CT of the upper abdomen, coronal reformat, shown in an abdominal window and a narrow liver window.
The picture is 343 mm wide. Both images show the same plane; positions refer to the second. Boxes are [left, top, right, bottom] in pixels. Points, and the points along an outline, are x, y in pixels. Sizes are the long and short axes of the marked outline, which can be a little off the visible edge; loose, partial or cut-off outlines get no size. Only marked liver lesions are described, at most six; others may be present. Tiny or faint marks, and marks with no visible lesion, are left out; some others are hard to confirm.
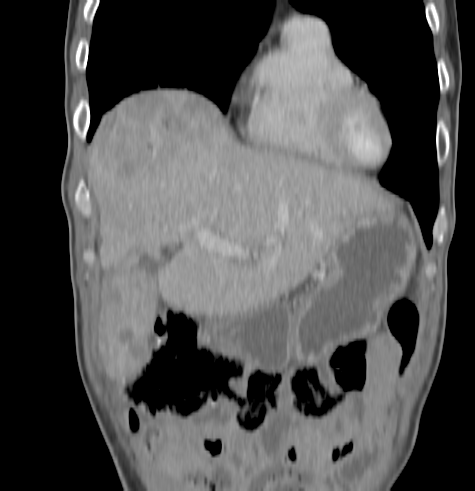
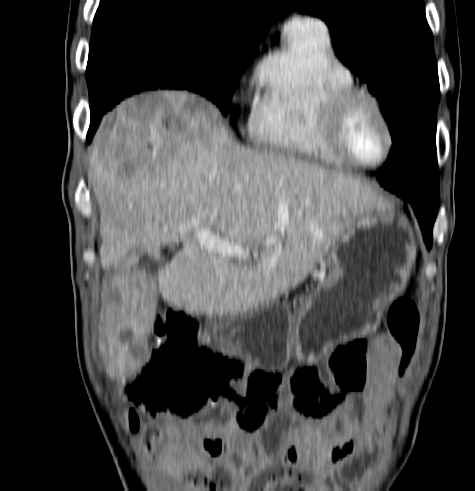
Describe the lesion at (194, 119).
Large faintly hypoattenuating lesion in the liver, subcapsular. Only its margin lies in this plane. Its attenuation is about 70 HU; the adjacent liver is about 85 HU. It could be a cluster of lesions or two adjacent lesions that have merged.
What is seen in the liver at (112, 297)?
Faintly hypoattenuating lesion in the right liver lobe, about 11 by 10 mm. Its attenuation is about 60 HU; the adjacent liver is about 75 HU.
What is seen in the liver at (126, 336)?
Hypoattenuating focal lesion in the right lobe, about 26 by 12 mm overall. Its attenuation is about 50 HU; the adjacent liver is about 80 HU. It may consist of adjoining lesions.